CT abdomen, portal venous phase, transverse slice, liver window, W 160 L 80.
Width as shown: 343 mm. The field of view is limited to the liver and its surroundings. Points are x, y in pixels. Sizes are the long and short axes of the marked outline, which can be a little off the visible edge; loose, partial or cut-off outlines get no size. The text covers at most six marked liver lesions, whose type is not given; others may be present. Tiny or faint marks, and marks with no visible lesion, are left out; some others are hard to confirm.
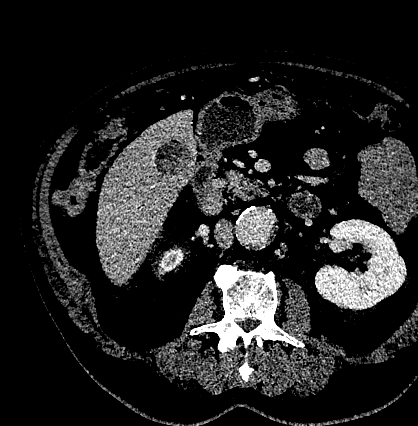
A poorly enhancing, hypoattenuating lesion is seen in the liver; it measures about 32 by 28 mm on this slice. Its attenuation is about 40 HU; the adjacent liver is about 80 HU.